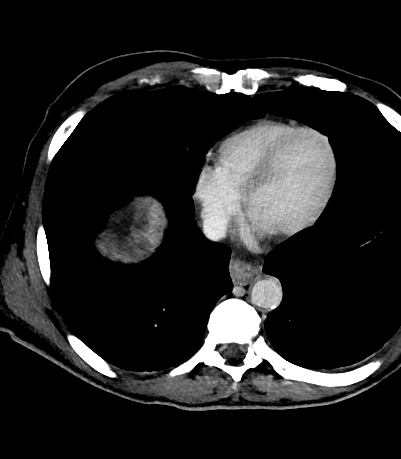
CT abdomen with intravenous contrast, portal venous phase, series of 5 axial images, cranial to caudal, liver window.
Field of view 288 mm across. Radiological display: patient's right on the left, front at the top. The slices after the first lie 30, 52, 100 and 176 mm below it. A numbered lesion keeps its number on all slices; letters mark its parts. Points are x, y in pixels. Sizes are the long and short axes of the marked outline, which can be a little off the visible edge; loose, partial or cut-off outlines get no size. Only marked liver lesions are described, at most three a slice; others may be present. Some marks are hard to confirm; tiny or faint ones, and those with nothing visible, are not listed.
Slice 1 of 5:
(1) There is a mass lesion mostly in the right hepatic lobe, subcapsular. This slice passes near its upper end. It is partially enhancing, ranging from about 5 to 65 HU. It lies at (124, 236).
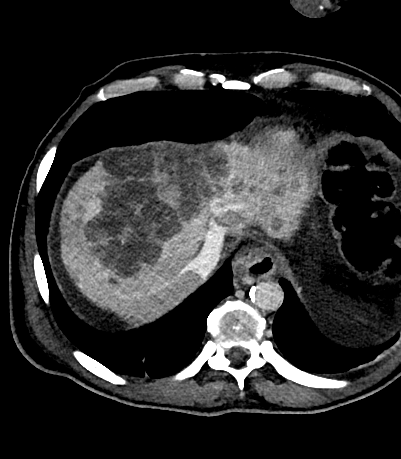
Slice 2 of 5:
There are five marked areas on this slice; they are parts of two liver lesions. (1a) Hypoattenuating, poorly enhancing part, 12.0 x 7.8 cm, in the liver, abutting the liver capsule, at (126, 235). (1b) Hypoattenuating part, 2.2 x 1.4 cm, mainly in the left lobe, at (231, 219). (1c) Hypoattenuating part in the left liver lobe, at (236, 185). Part 1a measures about 50 HU against about 105 HU in the liver around it.
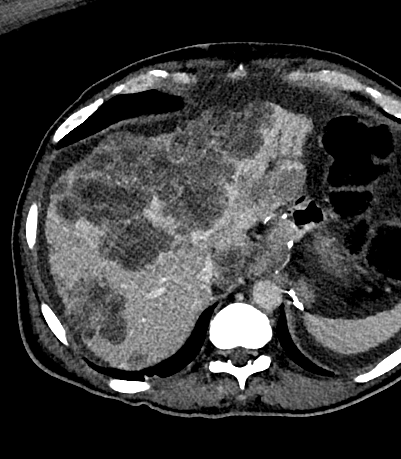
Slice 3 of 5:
There are four marked areas on this slice; they are parts of three liver lesions. (1a) Large hypoattenuating part in the liver, at (193, 181). (2) Poorly enhancing, hypoattenuating lesion, 5.4 x 4.4 cm, in the right liver lobe, toward the back, at (96, 311). (1b) 2.9 x 2.1 cm hypoattenuating, poorly enhancing part in the liver, at (228, 262). Part 1a is hypoattenuating to the liver parenchyma by about 50 HU (55 versus 105 HU). It is partially enhancing, ranging from about 30 to 90 HU.
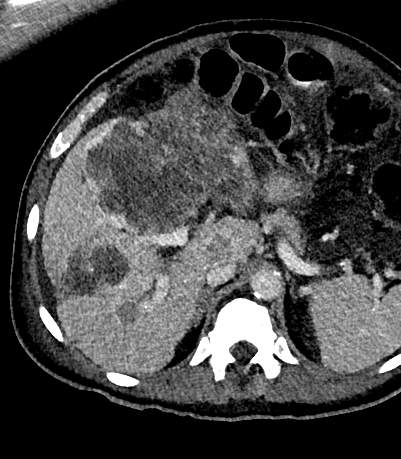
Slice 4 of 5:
This slice shows four marked areas, which belong to three liver lesions. (1a) Large poorly enhancing, hypoattenuating part in the liver, at (156, 174). (2) Oval poorly enhancing, hypoattenuating mass lesion, 5.5 x 3.7 cm, in the right lobe, at (89, 269). (1b) Hypoattenuating part, in the liver, at (219, 251). Part 1a measures about 55 HU against about 100 HU in the liver around it.
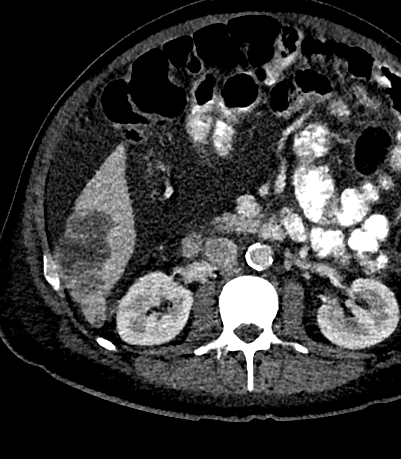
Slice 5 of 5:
(3) Hypoattenuating, poorly enhancing mass lesion in the right liver lobe, about 6.0 x 4.1 cm. It measures about 55 HU against about 105 HU in the liver around it.
Summary: These slices show six marked liver lesions in both lobes.